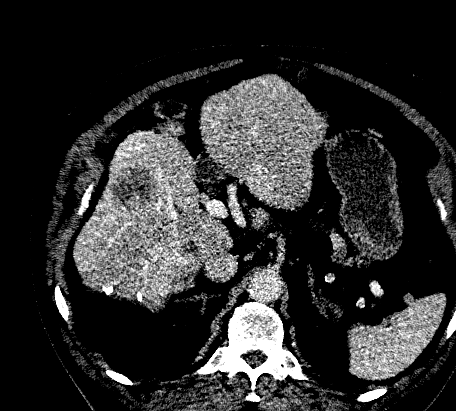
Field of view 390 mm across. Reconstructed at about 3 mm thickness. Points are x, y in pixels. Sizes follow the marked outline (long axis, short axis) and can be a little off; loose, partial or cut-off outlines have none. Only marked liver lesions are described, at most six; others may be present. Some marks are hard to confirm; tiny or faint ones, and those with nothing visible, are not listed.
Portal venous liver CT, axial image, narrow liver window (level 80, width 150 HU).
- Findings: Two marked liver lesions are seen on this slice. (1) 41 x 35 mm hypoattenuating, poorly enhancing lesion mostly in the right hepatic lobe, at (134, 187). (2) Heterogeneously enhancing lesion mostly in the right hepatic lobe, at (180, 269).
- Appearance: Lesion 1 is hypoattenuating to the liver parenchyma by about 45 HU (55 versus 100 HU).
- Impression: Multiple liver lesions in the right lobe.